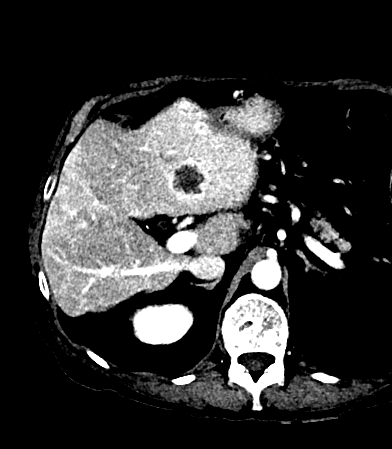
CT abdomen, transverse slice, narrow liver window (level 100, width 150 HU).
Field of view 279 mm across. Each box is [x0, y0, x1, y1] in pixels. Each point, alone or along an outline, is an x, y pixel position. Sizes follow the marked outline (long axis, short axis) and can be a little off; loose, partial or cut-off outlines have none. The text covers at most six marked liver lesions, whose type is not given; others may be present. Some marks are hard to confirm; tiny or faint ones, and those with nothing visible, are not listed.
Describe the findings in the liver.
A round hypoattenuating lesion is seen in the liver; it measures about 2.3 x 2.1 cm on this slice.
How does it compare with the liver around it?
Its attenuation is about 60 HU; the adjacent liver is about 145 HU. Its margin is well defined.
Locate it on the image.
Location on the image: [173, 165, 202, 192].